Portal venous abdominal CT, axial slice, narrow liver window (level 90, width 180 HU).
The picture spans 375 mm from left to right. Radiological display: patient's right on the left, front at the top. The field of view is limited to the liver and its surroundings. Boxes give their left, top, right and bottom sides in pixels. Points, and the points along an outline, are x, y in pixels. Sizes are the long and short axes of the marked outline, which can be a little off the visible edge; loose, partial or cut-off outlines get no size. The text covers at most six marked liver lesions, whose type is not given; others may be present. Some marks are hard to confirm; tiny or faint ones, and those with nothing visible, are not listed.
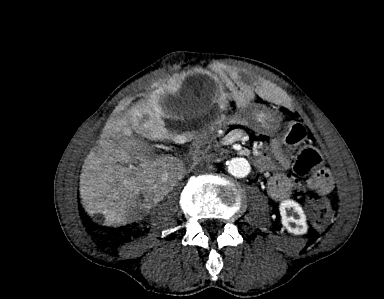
Five focal liver lesions are marked on this slice. (1) 67 by 58 mm rounded hypoattenuating, poorly enhancing mass mostly in the left hepatic lobe, within left=159, top=72, right=219, bottom=133. (2) Hypoattenuating lesion, in the right liver lobe, at (138, 207). (3) Ovoid hypoattenuating focal lesion, 16 by 9 mm, in the left liver lobe, within left=240, top=76, right=255, bottom=84. (4) Rounded hypoattenuating focal lesion, 12 by 11 mm, in the right lobe, within left=93, top=213, right=104, bottom=223. (5) Hypoattenuating focal lesion, in the liver, at (144, 118). It is larger on the slices above. Lesion 1's attenuation is about 50 HU; the adjacent liver is about 90 HU.